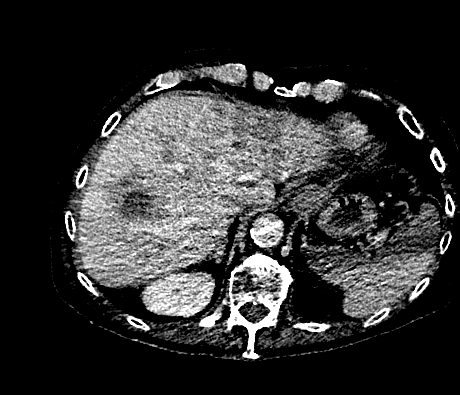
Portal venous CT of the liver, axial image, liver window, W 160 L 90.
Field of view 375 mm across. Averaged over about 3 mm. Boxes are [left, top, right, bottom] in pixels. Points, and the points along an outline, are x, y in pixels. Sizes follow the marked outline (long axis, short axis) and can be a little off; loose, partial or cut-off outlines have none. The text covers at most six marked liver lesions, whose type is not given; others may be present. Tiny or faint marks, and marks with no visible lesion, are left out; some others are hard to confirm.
Findings: This slice shows three marked areas, which belong to two liver lesions. (1) Large hypoattenuating lesion in the left liver lobe, at (256, 133). (2a) Hypoattenuating, poorly enhancing part, in the right liver lobe, at (131, 202). This slice passes near its upper end. (2b) Hypoattenuating part, in the liver, at (168, 157). It is larger on the slices below. Lesion 1's attenuation is about 85 HU; the adjacent liver is about 105 HU. It could be a cluster of lesions or two adjacent lesions that have merged.
IMPRESSION: Multiple liver lesions in both lobes. All are hypoattenuating to the liver.